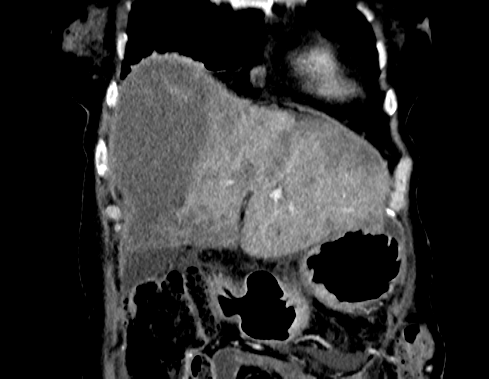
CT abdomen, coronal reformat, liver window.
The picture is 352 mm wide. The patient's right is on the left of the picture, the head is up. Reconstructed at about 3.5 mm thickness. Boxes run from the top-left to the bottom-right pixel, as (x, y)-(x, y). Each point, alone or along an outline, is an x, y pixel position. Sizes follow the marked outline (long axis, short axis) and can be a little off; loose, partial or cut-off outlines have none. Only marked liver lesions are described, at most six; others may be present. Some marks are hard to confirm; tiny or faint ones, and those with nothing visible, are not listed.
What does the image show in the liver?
There are at least five marked areas on this plane; they are parts of at least four liver lesions. (1) Large hypoattenuating lesion in the liver, at (153, 153). (2) Hypoattenuating mass lesion in the left hepatic lobe, subcapsular, at (341, 147). (3a) Faintly hypoattenuating part, in the left lobe, at (283, 142). (3b) Ovoid hypoattenuating part, 14 x 9 mm, in the left hepatic lobe, outline (248, 164) (252, 167) (252, 175) (247, 181) (241, 181) (239, 179) (239, 173) (245, 165). (4) Hypoattenuating lesion in the left hepatic lobe, at (365, 224). This plane passes near its edge.
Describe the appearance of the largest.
Lesion 1 is hypoattenuating to the liver parenchyma by about 25 HU (30 versus 55 HU). Its outline is notched, as when neighboring lesions touch.